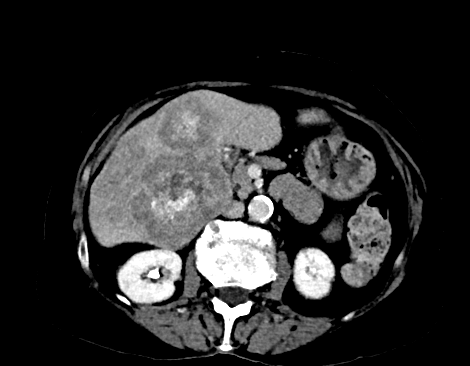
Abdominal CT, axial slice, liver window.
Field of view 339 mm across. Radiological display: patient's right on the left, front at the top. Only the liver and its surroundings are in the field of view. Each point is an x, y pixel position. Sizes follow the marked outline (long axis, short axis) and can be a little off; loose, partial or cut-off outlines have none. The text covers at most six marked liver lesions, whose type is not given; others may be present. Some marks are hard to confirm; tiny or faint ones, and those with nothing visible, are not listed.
Findings: There is a large mildly hypoattenuating mass in the liver. It measures about 85 HU against about 100 HU in the liver around it. It is heterogeneous, ranging from about 65 to 115 HU. It could be a cluster of lesions or two adjacent lesions that have merged. It lies at (170, 196).
IMPRESSION: Large mildly hypoattenuating mass in the liver on this slice.